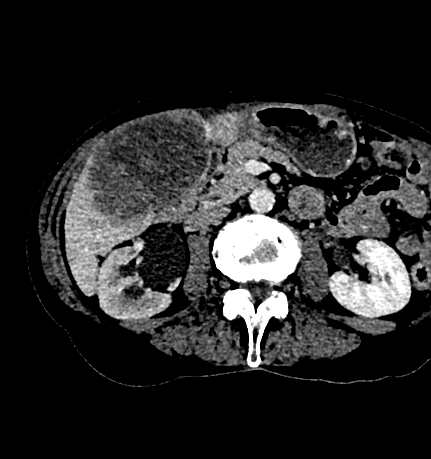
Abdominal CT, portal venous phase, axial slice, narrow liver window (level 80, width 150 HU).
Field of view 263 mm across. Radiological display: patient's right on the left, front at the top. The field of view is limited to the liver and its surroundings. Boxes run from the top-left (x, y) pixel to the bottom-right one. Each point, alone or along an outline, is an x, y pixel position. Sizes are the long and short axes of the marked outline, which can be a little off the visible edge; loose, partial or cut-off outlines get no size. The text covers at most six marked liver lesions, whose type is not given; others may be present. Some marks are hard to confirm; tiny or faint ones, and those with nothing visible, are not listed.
{"findings": "Poorly enhancing, hypoattenuating lesion mainly in the right lobe, subcapsular, about 8.2 x 5.7 cm.", "appearance": "It is hypoattenuating to the liver parenchyma by about 50 HU (40 versus 90 HU).", "position": "152,114 179,114 187,117 193,122 195,119 198,121 204,129 208,162 206,159 193,187 182,197 164,207 163,211 151,211 138,221 114,222 95,206 93,194 87,182 88,170 96,149 103,144 115,130 129,122.", "impression": "Poorly enhancing, hypoattenuating lesion mainly in the right lobe, up to 8.2 cm here."}